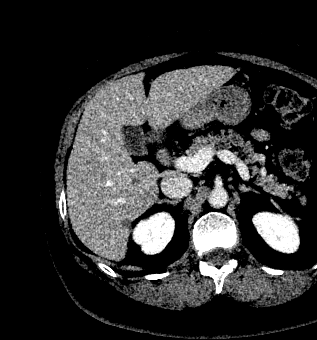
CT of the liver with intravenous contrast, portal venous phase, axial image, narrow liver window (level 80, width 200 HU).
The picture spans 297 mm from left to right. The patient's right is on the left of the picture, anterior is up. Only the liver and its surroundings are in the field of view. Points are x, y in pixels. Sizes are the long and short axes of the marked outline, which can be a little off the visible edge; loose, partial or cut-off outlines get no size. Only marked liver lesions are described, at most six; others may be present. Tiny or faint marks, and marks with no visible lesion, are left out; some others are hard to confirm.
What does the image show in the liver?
There is a hypoattenuating focal lesion in the right lobe, posteriorly, measuring about 7 mm. At this size it is too small to characterize.
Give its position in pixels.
It lies at (125, 223).